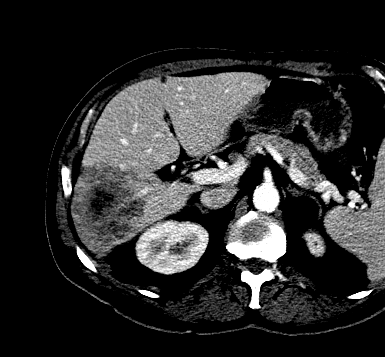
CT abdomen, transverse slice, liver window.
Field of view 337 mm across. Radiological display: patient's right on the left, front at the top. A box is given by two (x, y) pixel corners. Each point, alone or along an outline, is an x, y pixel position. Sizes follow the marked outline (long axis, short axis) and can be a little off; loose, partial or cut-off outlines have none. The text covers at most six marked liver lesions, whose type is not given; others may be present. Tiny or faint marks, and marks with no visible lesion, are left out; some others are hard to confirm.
On this image: A hypoattenuating lesion is seen in the right hepatic lobe; it measures about 72 by 55 mm on this slice. It is hypoattenuating to the liver parenchyma by about 40 HU (65 versus 105 HU). It is heterogeneous, ranging from about 25 to 90 HU. It lies within (74, 165)-(144, 241).
Impression: Hypoattenuating lesion in the right hepatic lobe, 7.2 cm on this slice.